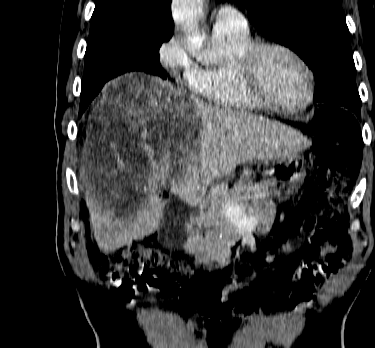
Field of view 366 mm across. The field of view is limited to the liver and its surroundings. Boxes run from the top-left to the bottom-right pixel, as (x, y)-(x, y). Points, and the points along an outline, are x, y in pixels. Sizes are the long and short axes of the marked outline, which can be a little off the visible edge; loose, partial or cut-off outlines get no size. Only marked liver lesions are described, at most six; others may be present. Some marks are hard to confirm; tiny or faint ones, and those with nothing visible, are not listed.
Portal venous abdominal CT, coronal reformat, narrow liver window (level 80, width 180 HU).
FINDINGS: Large hypoattenuating, poorly enhancing mass mainly in the right lobe, abutting the liver capsule. Its attenuation is about 45 HU; the adjacent liver is about 85 HU. It lies at (141, 121).
Impression: Large hypoattenuating, poorly enhancing mass mainly in the right lobe.